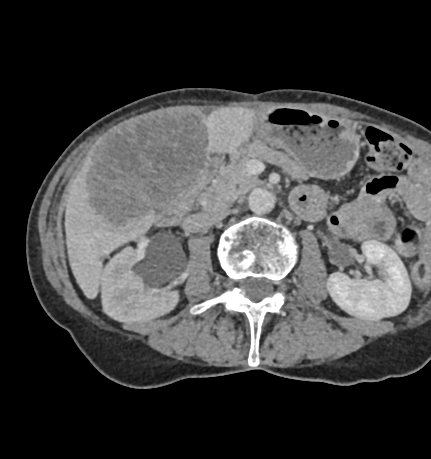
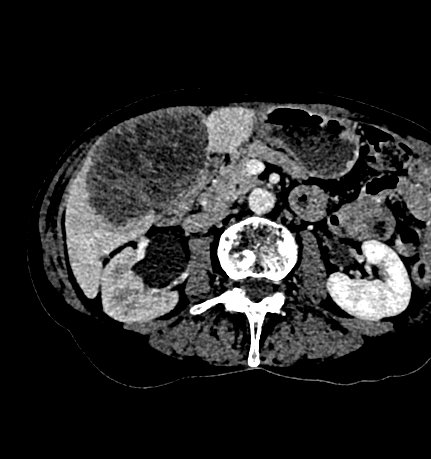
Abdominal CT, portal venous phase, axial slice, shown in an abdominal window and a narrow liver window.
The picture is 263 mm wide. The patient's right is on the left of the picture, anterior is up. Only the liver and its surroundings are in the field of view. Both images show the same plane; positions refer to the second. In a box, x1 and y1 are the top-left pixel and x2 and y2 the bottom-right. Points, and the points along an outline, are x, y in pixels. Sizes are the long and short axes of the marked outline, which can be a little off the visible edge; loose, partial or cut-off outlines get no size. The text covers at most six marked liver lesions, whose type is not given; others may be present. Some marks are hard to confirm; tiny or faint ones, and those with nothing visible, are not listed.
On this image: This slice shows an oval hypoattenuating, poorly enhancing mass mostly in the right hepatic lobe, subcapsular, about 89 x 62 mm. It is hypoattenuating to the liver parenchyma by about 55 HU (40 versus 95 HU). Its edge follows 170,109 193,109 201,113 209,122 211,127 211,142 206,153 207,165 205,163 202,164 192,190 182,202 173,208 163,212 152,211 138,221 125,225 111,225 93,209 89,202 85,177 95,148 114,127 137,117.
Conclusion: Oval hypoattenuating, poorly enhancing mass mostly in the right hepatic lobe, 8.9 cm on this slice.